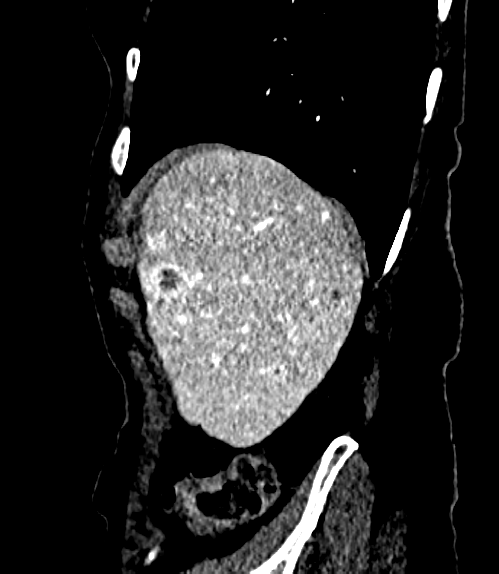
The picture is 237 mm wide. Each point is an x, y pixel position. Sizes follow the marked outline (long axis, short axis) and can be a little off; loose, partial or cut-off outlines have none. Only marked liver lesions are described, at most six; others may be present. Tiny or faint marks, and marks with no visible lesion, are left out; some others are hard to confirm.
Liver CT, sagittal reformat, liver window.
- Findings: Two focal liver lesions are marked on this plane. (1) 1.2 x 1.0 cm hypoattenuating lesion in the right lobe, at (168, 278). (2) Hypoattenuating lesion, 0.5 cm, in the right lobe, at (335, 294). Lesion 2 is too small to characterize.
- Appearance: Lesion 1 measures about 85 HU against about 160 HU in the liver around it. Its margin is well defined.
- Impression: Multiple liver lesions in the right lobe, up to 1.2 cm here.